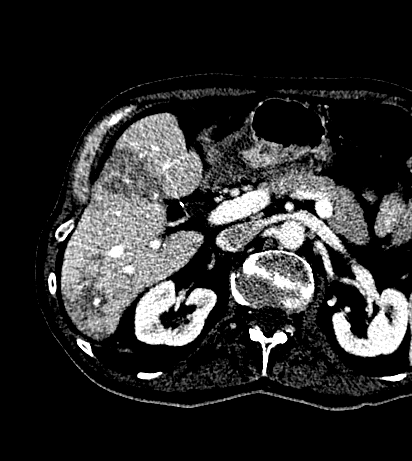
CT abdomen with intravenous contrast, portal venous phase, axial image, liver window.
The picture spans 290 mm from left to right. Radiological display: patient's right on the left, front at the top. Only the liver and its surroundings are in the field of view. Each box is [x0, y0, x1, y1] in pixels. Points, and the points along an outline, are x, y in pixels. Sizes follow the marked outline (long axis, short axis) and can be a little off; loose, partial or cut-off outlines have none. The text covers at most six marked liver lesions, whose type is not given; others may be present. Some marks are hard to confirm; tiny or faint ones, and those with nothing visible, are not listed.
Two focal liver lesions are marked on this slice. (1) Oval hypoattenuating mass, 43 by 33 mm, in the right liver lobe, subcapsular, within [101, 148, 160, 199]. (2) Hypoattenuating lesion in the right lobe, posteriorly, abutting the liver capsule, at (85, 301). Lesion 1's attenuation is about 90 HU; the adjacent liver is about 120 HU.